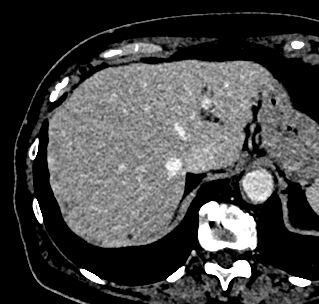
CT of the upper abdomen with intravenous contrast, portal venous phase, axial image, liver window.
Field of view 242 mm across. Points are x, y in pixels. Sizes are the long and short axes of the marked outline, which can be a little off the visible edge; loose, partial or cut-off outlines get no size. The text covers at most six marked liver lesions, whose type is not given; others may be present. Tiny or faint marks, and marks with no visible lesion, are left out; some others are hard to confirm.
{"findings": "A hypoattenuating lesion is seen in the right hepatic lobe, toward the back; it measures about 0.4 cm on this slice. It is too small to characterize.", "position": "It lies at (129, 236).", "impression": "Hypoattenuating lesion in the right hepatic lobe, 4 mm on this slice."}